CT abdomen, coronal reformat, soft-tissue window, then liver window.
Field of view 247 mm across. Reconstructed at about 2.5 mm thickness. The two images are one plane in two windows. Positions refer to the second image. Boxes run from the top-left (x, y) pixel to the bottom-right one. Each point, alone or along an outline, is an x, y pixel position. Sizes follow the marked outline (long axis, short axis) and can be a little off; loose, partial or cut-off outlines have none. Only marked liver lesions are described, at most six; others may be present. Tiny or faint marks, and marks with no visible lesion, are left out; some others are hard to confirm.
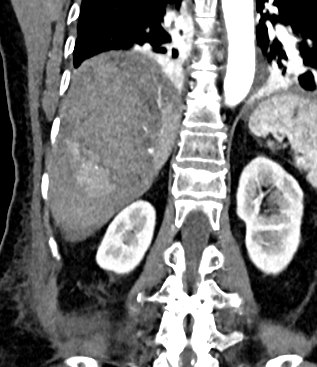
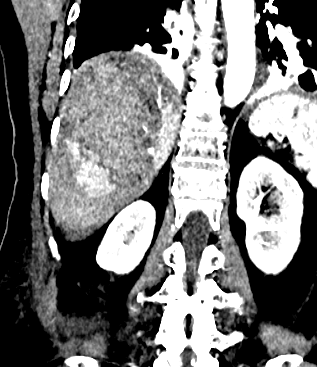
On this image: There is a large heterogeneous mass mainly in the right lobe. Position: (120, 113).
Impression: Large heterogeneous mass mainly in the right lobe.